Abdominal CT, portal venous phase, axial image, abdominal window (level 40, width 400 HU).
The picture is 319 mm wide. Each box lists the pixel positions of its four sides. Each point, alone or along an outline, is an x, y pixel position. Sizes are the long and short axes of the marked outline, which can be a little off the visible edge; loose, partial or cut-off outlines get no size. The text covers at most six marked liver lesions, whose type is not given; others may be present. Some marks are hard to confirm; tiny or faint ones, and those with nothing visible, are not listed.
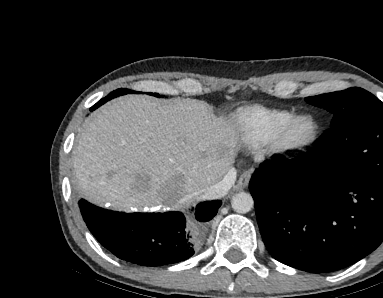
Findings: This slice shows five marked liver lesions. (1) 31 x 23 mm oval hypoattenuating, poorly enhancing mass lesion in the right lobe, toward the back, outline (178, 173) (182, 174) (185, 179) (184, 185) (185, 194) (175, 204) (171, 206) (164, 206) (157, 199) (156, 195) (157, 188) (169, 177). (2) Round hypoattenuating, poorly enhancing lesion, in the right hepatic lobe, toward the back, at (142, 183). It is larger on the slices below. (3) Lobulated hypoattenuating lesion, in the liver, at (221, 151). (4) 6 mm hypoattenuating lesion in the right lobe, within left=107, top=171, right=113, bottom=177. (5) Hypoattenuating focal lesion, in the liver, at (184, 139). This slice passes near its lower end. Lesion 4 is too small to characterize. Lesion 1's attenuation is about 60 HU; the adjacent liver is about 90 HU.
Summary: Five liver lesions on this slice. All are hypoattenuating to the liver.